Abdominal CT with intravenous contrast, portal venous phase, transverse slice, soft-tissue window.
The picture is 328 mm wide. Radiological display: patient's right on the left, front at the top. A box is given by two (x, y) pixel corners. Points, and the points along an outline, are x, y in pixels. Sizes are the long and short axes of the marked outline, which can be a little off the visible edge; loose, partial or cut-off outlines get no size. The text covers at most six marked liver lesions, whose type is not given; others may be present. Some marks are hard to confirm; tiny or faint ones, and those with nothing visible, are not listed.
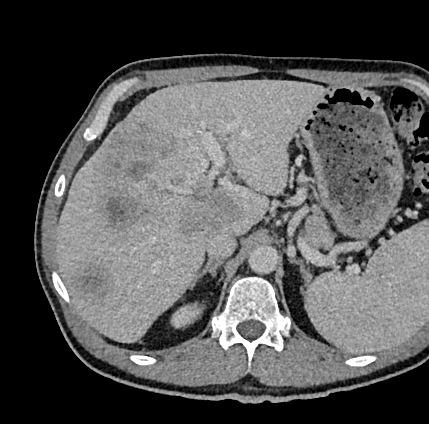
Findings: This slice shows four marked areas, which belong to two liver lesions. (1a) 62 x 44 mm hypoattenuating part mostly in the right hepatic lobe, within (97, 123)-(173, 181). (1b) 51 x 39 mm hypoattenuating part in the liver, within (179, 183)-(243, 235). (1c) 40 x 33 mm hypoattenuating, poorly enhancing part in the right liver lobe, within (100, 186)-(151, 230). (2) Round hypoattenuating mass, 33 x 31 mm, in the right liver lobe, posteriorly, within (72, 262)-(113, 303). Part 1a measures about 70 HU against about 90 HU in the liver around it.
Impression: Multiple liver lesions, up to 6.2 cm here. All are hypoattenuating to the liver.